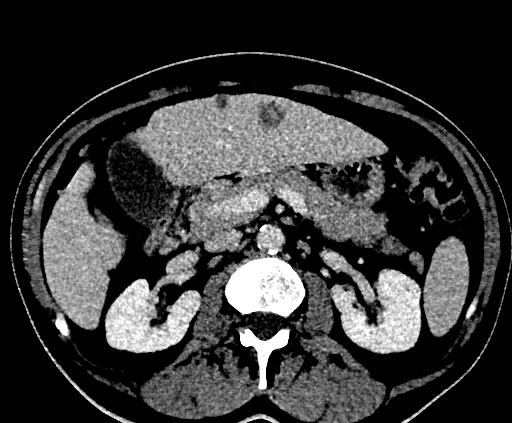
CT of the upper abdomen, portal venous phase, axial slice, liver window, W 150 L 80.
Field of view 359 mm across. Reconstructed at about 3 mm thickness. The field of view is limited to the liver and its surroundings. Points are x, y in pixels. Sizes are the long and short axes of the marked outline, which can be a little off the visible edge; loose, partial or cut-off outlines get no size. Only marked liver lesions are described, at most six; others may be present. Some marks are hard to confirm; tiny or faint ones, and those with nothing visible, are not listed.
Two focal liver lesions are marked on this slice. (1) Rounded hypoattenuating, poorly enhancing lesion, 20 x 19 mm, in the left hepatic lobe, at (271, 114). (2) Hypoattenuating focal lesion, 9 mm, in the left liver lobe, at (221, 102). Lesion 2 is too small to characterize. Lesion 1 measures about 55 HU against about 95 HU in the liver around it.